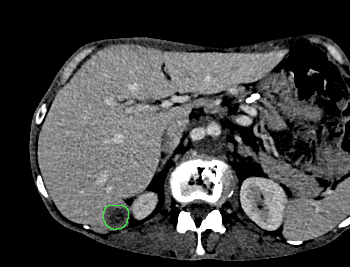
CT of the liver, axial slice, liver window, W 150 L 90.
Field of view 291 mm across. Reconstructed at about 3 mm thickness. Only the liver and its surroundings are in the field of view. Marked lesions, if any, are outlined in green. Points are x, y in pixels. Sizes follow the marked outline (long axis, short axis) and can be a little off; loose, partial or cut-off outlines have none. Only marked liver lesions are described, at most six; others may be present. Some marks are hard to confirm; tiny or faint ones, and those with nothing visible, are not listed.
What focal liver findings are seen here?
This slice shows a round hypoattenuating lesion in the right lobe, toward the back, about 21 by 20 mm.
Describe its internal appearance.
It measures about 45 HU against about 90 HU in the liver around it.